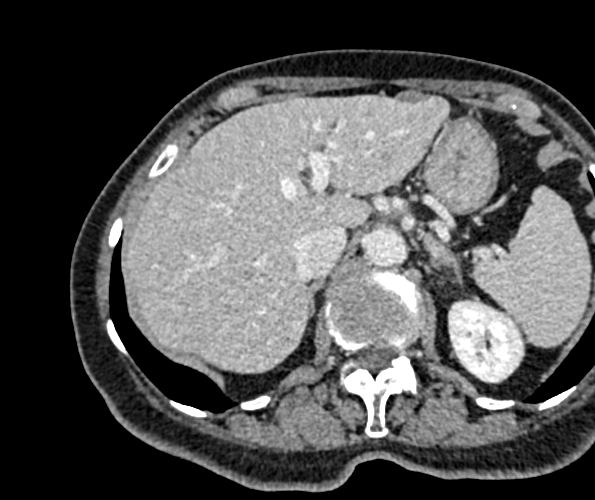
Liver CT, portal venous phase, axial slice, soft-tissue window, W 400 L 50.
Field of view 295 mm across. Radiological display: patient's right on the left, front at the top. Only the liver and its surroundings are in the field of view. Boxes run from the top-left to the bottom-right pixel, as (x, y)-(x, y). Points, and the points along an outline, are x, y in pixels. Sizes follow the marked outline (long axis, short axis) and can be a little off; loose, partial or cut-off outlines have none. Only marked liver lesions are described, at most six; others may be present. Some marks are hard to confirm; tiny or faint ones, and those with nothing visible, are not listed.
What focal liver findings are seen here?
A hypoattenuating focal lesion is seen in the left lobe, subcapsular.
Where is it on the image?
Position: (410, 97).